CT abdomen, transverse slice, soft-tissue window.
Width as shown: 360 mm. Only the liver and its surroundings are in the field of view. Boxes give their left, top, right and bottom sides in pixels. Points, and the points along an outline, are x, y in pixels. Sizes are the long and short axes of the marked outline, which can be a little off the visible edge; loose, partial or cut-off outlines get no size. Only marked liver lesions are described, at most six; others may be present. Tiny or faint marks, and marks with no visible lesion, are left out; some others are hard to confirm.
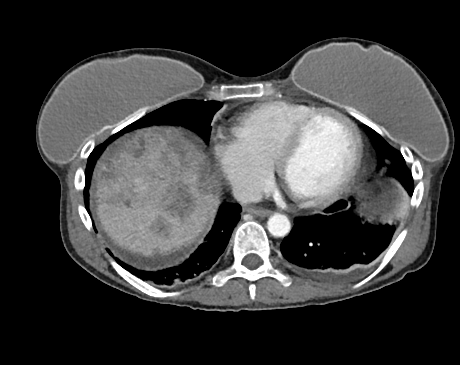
On this image: There are three marked areas on this slice; they are parts of two liver lesions. (1a) Large lobulated hypoattenuating part mostly in the right hepatic lobe, at (177, 200). It is larger on the slices below. (1b) Hypoattenuating part in the liver, at (176, 148). This slice passes near its upper end. (2) Hypoattenuating lesion, in the right lobe, at (127, 199). Part 1a's attenuation is about 55 HU; the adjacent liver is about 90 HU. It could be a cluster of lesions or two adjacent lesions that have merged.
Conclusion: Multiple liver lesions. All are hypoattenuating to the liver.